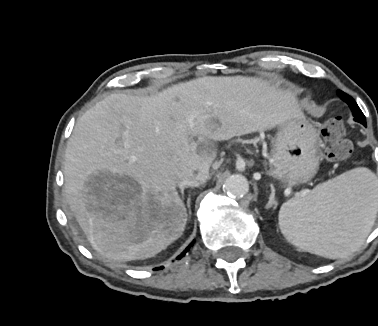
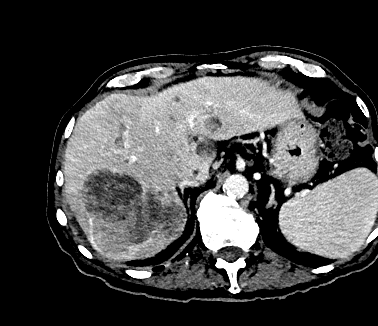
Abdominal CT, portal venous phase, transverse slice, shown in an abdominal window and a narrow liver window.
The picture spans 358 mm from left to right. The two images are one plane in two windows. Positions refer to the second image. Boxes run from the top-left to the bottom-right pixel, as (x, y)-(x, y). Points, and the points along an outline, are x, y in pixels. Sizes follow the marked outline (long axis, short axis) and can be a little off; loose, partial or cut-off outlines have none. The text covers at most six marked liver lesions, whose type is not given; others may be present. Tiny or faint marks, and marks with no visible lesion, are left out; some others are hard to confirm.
FINDINGS: This slice shows four marked liver lesions. (1) Poorly enhancing, hypoattenuating mass, 102 by 66 mm, in the right hepatic lobe, outline (102, 170) (120, 175) (128, 175) (139, 183) (144, 192) (149, 190) (161, 192) (179, 203) (184, 210) (184, 221) (179, 233) (174, 236) (156, 233) (140, 243) (128, 244) (123, 249) (109, 248) (99, 229) (102, 223) (86, 209) (82, 194) (87, 177) (94, 172). (2) Round hypoattenuating lesion, in the left hepatic lobe, at (213, 123). This slice passes near its upper end. (3) Hypoattenuating, poorly enhancing lesion in the liver, at (204, 146). It is larger on the slices below. (4) Hypoattenuating lesion, 5 mm, in the liver, within (175, 97)-(179, 100). At this size, lesion 4 is too small to characterize. Lesion 1 measures about 60 HU against about 100 HU in the liver around it.
IMPRESSION: Multiple liver lesions in both lobes, up to 10.2 cm here. All are hypoattenuating to the liver.